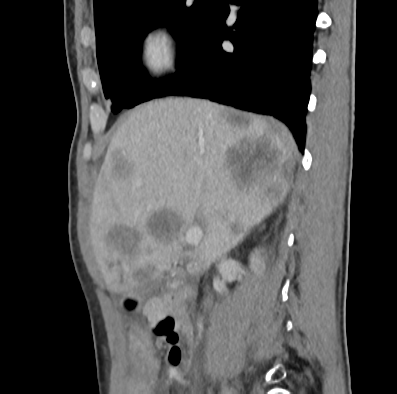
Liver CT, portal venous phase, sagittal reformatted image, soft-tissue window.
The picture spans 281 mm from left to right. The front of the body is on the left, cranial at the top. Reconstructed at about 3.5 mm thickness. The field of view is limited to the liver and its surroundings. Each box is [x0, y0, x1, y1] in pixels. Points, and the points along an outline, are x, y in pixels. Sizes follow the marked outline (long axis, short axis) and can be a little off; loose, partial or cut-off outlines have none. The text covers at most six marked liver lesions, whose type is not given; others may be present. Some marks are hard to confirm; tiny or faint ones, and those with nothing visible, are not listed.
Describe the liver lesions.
This plane shows five marked areas, which belong to four liver lesions. (1a) Lobulated hypoattenuating part in the liver, 61 by 48 mm overall, outline 269,120 275,121 282,127 282,133 276,141 283,160 289,161 291,164 290,177 284,183 282,195 277,202 271,205 264,204 259,192 255,189 252,191 239,191 231,181 224,164 226,152 232,145 245,135 261,133. (2) Hypoattenuating mass lesion, in the liver, at (164, 227). (3) Oval hypoattenuating lesion, 22 by 16 mm, in the liver, outline 117,150 120,151 133,166 131,175 125,180 118,180 114,177 111,171 111,154. (1b) 24 by 13 mm poorly enhancing, hypoattenuating part in the liver, outline 223,107 232,107 233,109 244,111 245,113 249,114 251,117 250,125 244,127 243,129 230,125 220,113. (4) 11 by 9 mm poorly enhancing, hypoattenuating lesion in the liver, outline 234,221 238,221 242,227 242,232 238,235 232,233 230,229 230,224.
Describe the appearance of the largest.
Part 1a is hypoattenuating to the liver parenchyma by about 40 HU (50 versus 90 HU). It enhances only in part, measuring from about 20 to 75 HU. Its outline is notched, as when neighboring lesions touch.